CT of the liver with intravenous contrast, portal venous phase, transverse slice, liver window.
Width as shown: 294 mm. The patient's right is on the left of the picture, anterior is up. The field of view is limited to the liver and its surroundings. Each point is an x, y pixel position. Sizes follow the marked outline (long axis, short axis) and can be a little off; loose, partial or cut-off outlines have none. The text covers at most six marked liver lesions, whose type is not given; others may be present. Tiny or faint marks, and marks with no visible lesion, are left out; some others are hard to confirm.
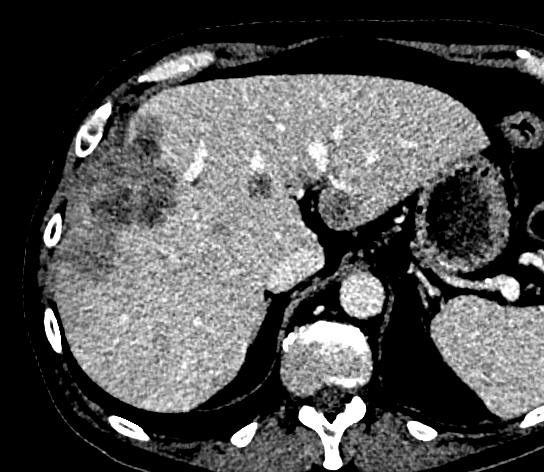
At least four marked liver lesions are seen on this slice. (1) Hypoattenuating mass, 95 by 55 mm overall, in the right hepatic lobe, at (127, 184). (2) 23 by 20 mm round hypoattenuating lesion mainly in the left lobe, subcapsular, at (340, 209). (3) 13 by 12 mm poorly enhancing, hypoattenuating focal lesion in the liver, at (260, 185). (4) Hypoattenuating focal lesion in the liver, at (220, 228). It is larger on the slices above. Lesion 1 measures about 65 HU against about 100 HU in the liver around it. Its outline is notched, as when neighboring lesions touch.